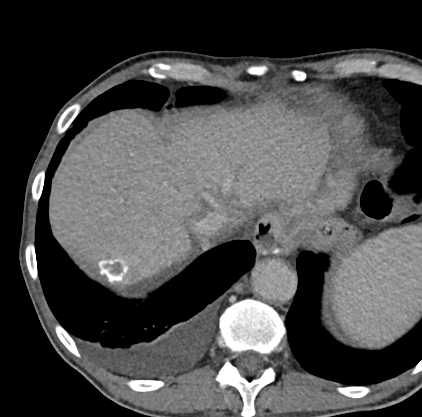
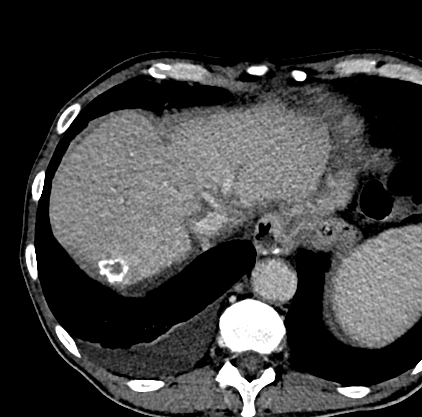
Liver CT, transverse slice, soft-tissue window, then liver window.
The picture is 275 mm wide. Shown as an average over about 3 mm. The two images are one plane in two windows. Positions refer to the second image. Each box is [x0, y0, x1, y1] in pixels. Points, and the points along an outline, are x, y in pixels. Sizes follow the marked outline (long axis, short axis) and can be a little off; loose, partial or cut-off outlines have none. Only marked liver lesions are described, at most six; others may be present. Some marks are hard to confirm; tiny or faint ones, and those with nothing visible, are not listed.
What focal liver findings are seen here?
A hyperattenuating lesion is seen in the right liver lobe, toward the back, abutting the liver capsule.
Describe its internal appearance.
It is hyperattenuating to the liver parenchyma by about 35 HU (115 versus 80 HU).
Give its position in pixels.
It lies at (109, 272).